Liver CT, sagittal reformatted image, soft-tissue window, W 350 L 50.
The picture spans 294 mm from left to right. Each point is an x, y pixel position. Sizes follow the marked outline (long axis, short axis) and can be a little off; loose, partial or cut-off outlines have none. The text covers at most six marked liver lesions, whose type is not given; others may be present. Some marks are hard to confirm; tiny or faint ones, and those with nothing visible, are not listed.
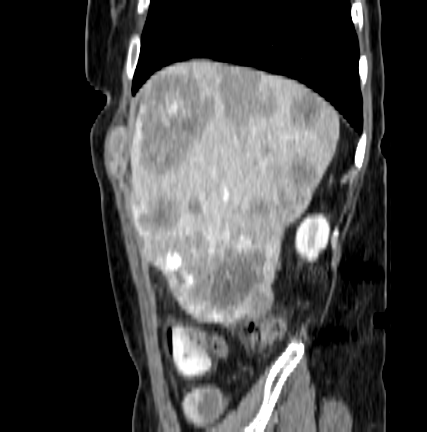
Findings: This plane shows eight marked areas, which belong to four liver lesions. (1a) Hypoattenuating part in the right hepatic lobe, subcapsular, 108 by 54 mm overall, at (178, 108). (1b) Large heterogeneous part, in the right lobe, at (215, 285). (2a) Lobulated hypoattenuating part in the right lobe, posteriorly, 43 by 22 mm overall, at (301, 175). (1c) 32 by 30 mm hypoattenuating part in the right lobe, anteriorly, at (160, 214). (1d) 23 by 18 mm hypoattenuating part in the right liver lobe, toward the back, at (302, 111). (2b) 16 by 14 mm hypoattenuating part in the right lobe, at (261, 208). Part 1a's attenuation is about 85 HU; the adjacent liver is about 130 HU. It is heterogeneous, ranging from about 65 to 125 HU. It may consist of adjoining lesions.
Summary: Multiple liver lesions in the right lobe.